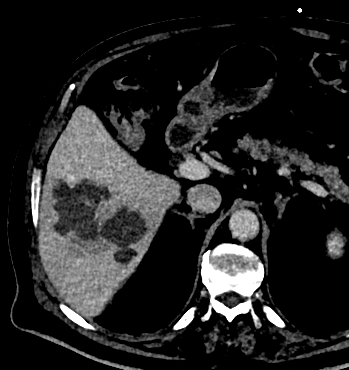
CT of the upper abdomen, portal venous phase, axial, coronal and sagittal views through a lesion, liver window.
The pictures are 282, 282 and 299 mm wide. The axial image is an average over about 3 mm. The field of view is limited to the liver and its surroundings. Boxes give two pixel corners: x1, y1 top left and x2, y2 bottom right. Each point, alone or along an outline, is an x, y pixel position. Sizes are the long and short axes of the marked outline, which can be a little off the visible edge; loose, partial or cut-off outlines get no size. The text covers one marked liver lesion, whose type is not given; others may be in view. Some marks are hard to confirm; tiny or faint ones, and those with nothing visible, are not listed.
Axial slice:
A large lobulated hypoattenuating mass is seen in the right lobe. It is hypoattenuating to the liver parenchyma by about 60 HU (35 versus 95 HU). It is partially enhancing, ranging from about 20 to 80 HU. It may consist of adjoining lesions. It is well defined. Position: (91, 227).
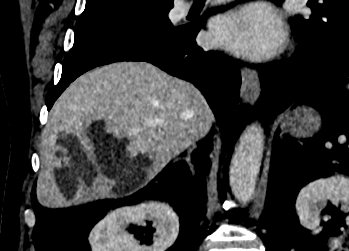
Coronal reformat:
It lies at (96, 164).
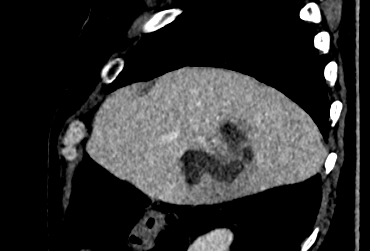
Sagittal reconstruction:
Position: (224, 173).
Impression: Large lobulated hypoattenuating mass in the right lobe.